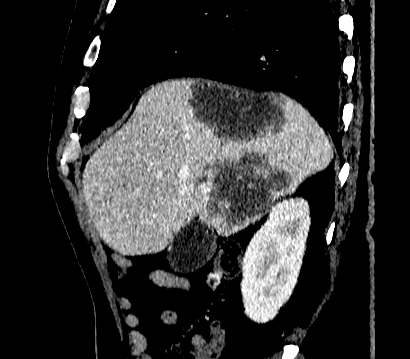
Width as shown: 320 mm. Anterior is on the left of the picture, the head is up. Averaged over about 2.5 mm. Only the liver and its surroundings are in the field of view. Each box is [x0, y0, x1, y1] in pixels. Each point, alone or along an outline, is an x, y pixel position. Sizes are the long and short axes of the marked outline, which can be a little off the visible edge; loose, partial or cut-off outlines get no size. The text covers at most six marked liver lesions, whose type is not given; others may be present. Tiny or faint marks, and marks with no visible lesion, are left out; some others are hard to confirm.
Abdominal CT, portal venous phase, sagittal reformat, liver window, W 160 L 70.
Findings: This plane shows two marked areas that join into one lesion outside it. (1a) Ovoid hypoattenuating part, 78 x 44 mm, in the right hepatic lobe, within [189, 80, 284, 140]. (1b) 69 x 52 mm poorly enhancing, hypoattenuating part in the right hepatic lobe, within [208, 153, 289, 230]. Part 1a measures about 25 HU against about 95 HU in the liver around it.